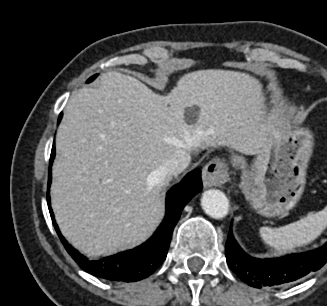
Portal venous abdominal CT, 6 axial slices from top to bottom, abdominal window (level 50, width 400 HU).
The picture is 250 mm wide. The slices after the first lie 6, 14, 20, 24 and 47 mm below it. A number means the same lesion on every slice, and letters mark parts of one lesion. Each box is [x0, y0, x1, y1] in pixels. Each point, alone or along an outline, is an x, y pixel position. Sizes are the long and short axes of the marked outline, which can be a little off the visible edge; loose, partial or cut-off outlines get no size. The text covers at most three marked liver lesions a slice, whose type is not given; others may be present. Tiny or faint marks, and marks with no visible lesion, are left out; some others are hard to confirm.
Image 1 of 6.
(1) A hypoattenuating lesion is seen in the left liver lobe; it measures about 1.6 x 1.2 cm on this slice. It measures about 10 HU against about 110 HU in the liver around it. Its margin is well defined. Its bounding box is [184, 105, 199, 123].
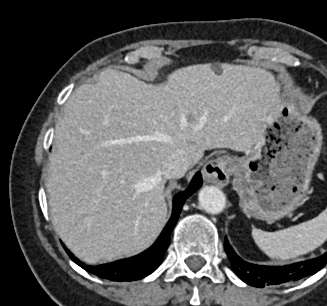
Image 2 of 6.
Two marked liver lesions are seen on this slice. (2) 1.1 x 0.8 cm oval hypoattenuating focal lesion in the left liver lobe, within [211, 62, 222, 74]. (1) Hypoattenuating lesion, in the left hepatic lobe, at (190, 118). It is larger on the slices above. Lesion 2 is hypoattenuating to the liver parenchyma by about 90 HU (20 versus 110 HU). Its margin is well defined.
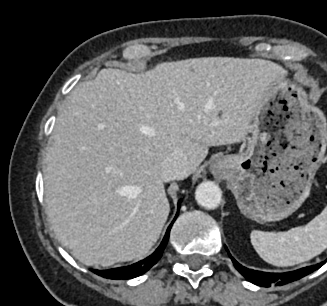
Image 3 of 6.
This slice shows two marked liver lesions. (3) 0.6 cm hypoattenuating lesion in the left liver lobe, within [217, 111, 222, 118]. (4) 0.3 cm hypoattenuating lesion in the left hepatic lobe, within [191, 68, 193, 71]. At this size, both are too small to characterize.
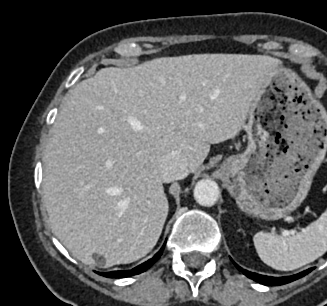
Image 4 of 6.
(5) This slice shows an ovoid hypoattenuating lesion in the right liver lobe, toward the back, about 1.2 x 0.9 cm. It is hypoattenuating to the liver parenchyma by about 90 HU (15 versus 105 HU). It is well defined. It lies within [92, 253, 105, 265].
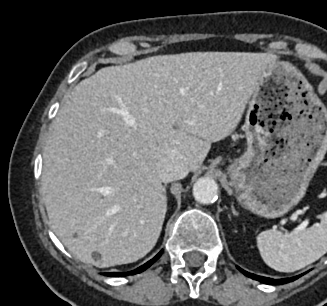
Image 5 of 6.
Two marked liver lesions are seen on this slice. (5) 0.9 x 0.7 cm hypoattenuating lesion in the right hepatic lobe, posteriorly, within [92, 252, 101, 261]. (6) Hypoattenuating lesion, 0.5 cm, in the right liver lobe, toward the back, within [72, 232, 78, 237]. At this size, lesion 6 is too small to characterize.
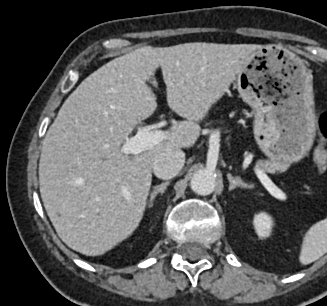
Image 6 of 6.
(7) This slice shows a hypoattenuating focal lesion in the right hepatic lobe, posteriorly, about 0.3 cm. At this size it is too small to characterize. Its bounding box is [57, 213, 60, 216].
Conclusion: These slices show seven marked liver lesions in both lobes. The largest spans 12 mm transverse, 15 mm anteroposterior and 13 mm craniocaudal, volume about 1.2 mL.